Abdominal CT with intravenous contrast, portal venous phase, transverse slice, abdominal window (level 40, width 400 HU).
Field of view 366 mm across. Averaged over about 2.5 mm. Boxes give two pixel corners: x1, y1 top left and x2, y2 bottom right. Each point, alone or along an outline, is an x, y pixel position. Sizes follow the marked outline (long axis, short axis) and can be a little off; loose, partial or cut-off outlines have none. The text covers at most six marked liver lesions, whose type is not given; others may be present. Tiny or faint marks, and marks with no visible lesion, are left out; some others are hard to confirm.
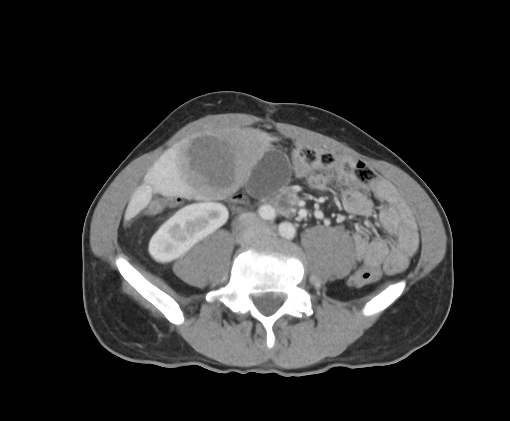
There is a large poorly enhancing, hypoattenuating mass lesion in the liver. It measures about 45 HU against about 85 HU in the liver around it. Position: (212, 163).